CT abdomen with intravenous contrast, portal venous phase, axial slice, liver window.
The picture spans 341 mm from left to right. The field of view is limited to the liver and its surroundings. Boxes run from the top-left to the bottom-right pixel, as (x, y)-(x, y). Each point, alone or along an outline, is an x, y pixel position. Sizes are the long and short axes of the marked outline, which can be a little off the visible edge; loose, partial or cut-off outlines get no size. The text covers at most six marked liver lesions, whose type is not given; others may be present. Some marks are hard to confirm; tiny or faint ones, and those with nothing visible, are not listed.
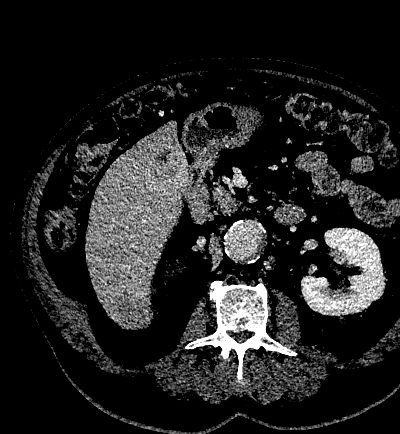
Findings: This slice shows two marked liver lesions. (1) Rounded slightly hypoattenuating lesion in the right liver lobe, toward the back, at (131, 310). It is larger on the slices above. (2) Lesion with heterogeneous contrast enhancement in the liver, at (166, 164). Lesion 1 measures about 75 HU against about 90 HU in the liver around it.
Conclusion: Multiple liver lesions.